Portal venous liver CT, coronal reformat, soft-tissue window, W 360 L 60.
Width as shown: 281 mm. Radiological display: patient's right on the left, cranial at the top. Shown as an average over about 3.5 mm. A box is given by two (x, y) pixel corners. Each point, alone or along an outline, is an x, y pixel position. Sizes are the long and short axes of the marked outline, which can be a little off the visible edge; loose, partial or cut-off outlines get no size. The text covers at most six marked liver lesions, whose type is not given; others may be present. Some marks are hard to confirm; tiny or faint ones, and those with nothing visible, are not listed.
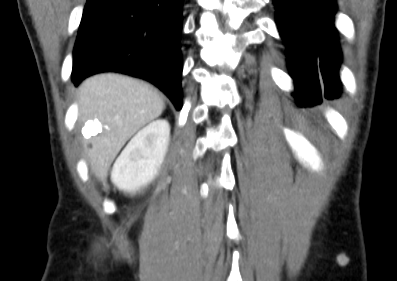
Description: This plane shows two marked liver lesions. (1) Markedly hyperattenuating lesion, 1.6 x 1.3 cm, in the right hepatic lobe, outline (87, 120) (98, 121) (102, 127) (100, 133) (92, 137) (84, 137) (82, 135) (82, 130). (2) Hypoattenuating focal lesion, 0.5 cm, in the right hepatic lobe, outline (88, 144) (92, 144) (93, 149) (89, 149). Lesion 2 is too small to characterize. A markedly hyperattenuating focus of over 1000 HU lies within lesion 1 at (91, 128).
Impression: Two liver lesions in the right lobe, the largest 1.6 cm on this plane.